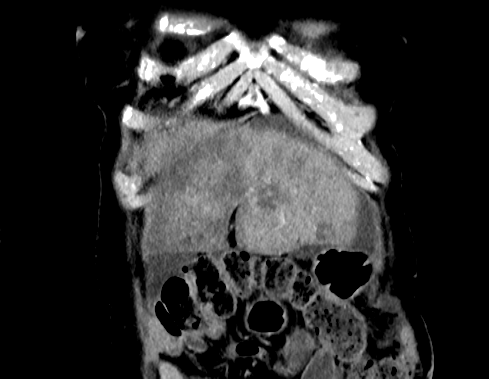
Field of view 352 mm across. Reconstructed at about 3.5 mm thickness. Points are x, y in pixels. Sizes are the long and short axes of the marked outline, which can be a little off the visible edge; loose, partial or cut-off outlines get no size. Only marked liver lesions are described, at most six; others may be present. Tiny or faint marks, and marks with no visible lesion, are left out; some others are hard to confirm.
CT abdomen, coronal reformat, narrow liver window (level 50, width 200 HU).
There are at least five marked areas on this plane; they are parts of at least three liver lesions. (1) Hypoattenuating lesion in the liver, at (172, 176). This plane passes near its edge. (2a) 2.5 x 2.2 cm hypoattenuating part in the left liver lobe, at (269, 196). (2b) Hypoattenuating part, in the left hepatic lobe, at (231, 184). (2c) Faintly hypoattenuating part, in the left lobe, at (293, 164). (3) 1.5 x 1.4 cm hypoattenuating focal lesion in the left lobe, at (324, 231). Lesion 1's attenuation is about 30 HU; the adjacent liver is about 50 HU. It may consist of adjoining lesions.